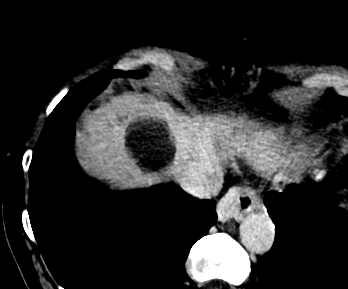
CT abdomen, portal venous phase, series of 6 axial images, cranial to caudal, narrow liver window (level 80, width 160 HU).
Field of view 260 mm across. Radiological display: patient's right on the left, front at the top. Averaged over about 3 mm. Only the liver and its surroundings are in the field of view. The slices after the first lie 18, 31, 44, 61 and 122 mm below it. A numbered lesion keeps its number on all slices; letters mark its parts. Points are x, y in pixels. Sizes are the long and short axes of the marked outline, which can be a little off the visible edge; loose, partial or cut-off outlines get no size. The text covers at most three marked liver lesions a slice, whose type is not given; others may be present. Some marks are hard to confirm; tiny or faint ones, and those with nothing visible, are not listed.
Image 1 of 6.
(1) There is a hypoattenuating lesion in the liver, measuring about 44 x 36 mm. It is hypoattenuating to the liver parenchyma by about 85 HU (10 versus 95 HU).
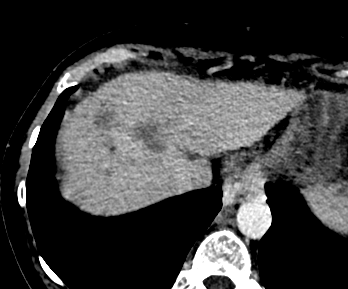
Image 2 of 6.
Two focal liver lesions are marked on this slice. (1) Oval hypoattenuating lesion in the liver, at (149, 132). This slice passes near its lower end. (2) Hypoattenuating focal lesion, 18 x 15 mm, in the right hepatic lobe, at (104, 119). Lesion 1 is hypoattenuating to the liver parenchyma by about 30 HU (65 versus 95 HU).
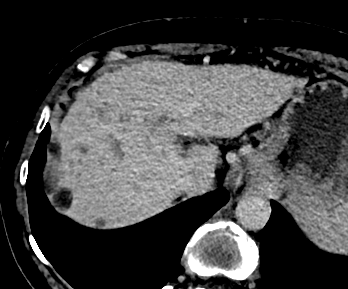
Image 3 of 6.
This slice shows at least three marked liver lesions. (3) Rounded hypoattenuating lesion, 16 x 14 mm, in the right hepatic lobe, toward the back, at (63, 197). (4) 5 mm hypoattenuating lesion in the right lobe, toward the back, at (100, 222). (5) Hypoattenuating focal lesion in the left lobe, at (295, 91). At this size, lesion 4 is too small to characterize. Lesion 3 measures about 15 HU against about 95 HU in the liver around it.
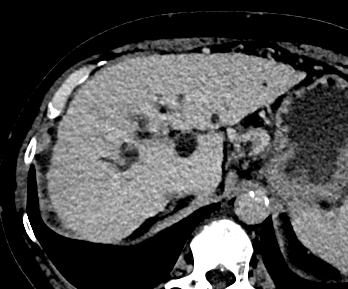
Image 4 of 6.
Four focal liver lesions are marked on this slice. (6) Hypoattenuating focal lesion, 19 x 17 mm, in the liver, at (185, 144). (7) Hypoattenuating lesion, 8 mm, in the left lobe, at (215, 119). (8) 4 mm hypoattenuating focal lesion in the left lobe, at (264, 84). At this size, lesions 7 and 8 are too small to characterize. Lesion 6 measures about 15 HU against about 100 HU in the liver around it. It is well defined.
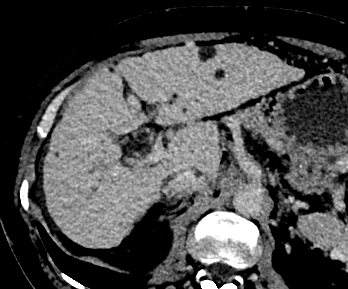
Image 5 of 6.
Four focal liver lesions are marked on this slice. (9) Hypoattenuating lesion, 14 x 12 mm, in the left lobe, subcapsular, at (207, 51). (10) 8 mm hypoattenuating lesion in the left lobe, at (219, 74). (11) 4 mm hypoattenuating focal lesion in the liver, at (111, 69). At this size, lesions 10 and 11 are too small to characterize. Lesion 9 is hypoattenuating to the liver parenchyma by about 75 HU (20 versus 95 HU). It is well defined.
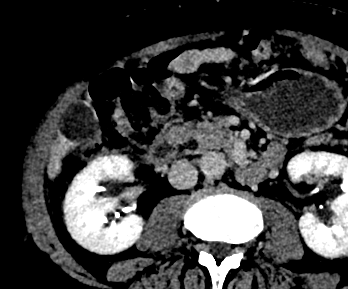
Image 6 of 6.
(12) A focal lesion is seen in the right liver lobe; it measures about 25 x 25 mm on this slice.
Impression: More than 15 liver lesions are marked in the scan in both lobes. The largest spans 37 mm transverse, 43 mm anteroposterior and 43 mm craniocaudal, volume about 32 mL.